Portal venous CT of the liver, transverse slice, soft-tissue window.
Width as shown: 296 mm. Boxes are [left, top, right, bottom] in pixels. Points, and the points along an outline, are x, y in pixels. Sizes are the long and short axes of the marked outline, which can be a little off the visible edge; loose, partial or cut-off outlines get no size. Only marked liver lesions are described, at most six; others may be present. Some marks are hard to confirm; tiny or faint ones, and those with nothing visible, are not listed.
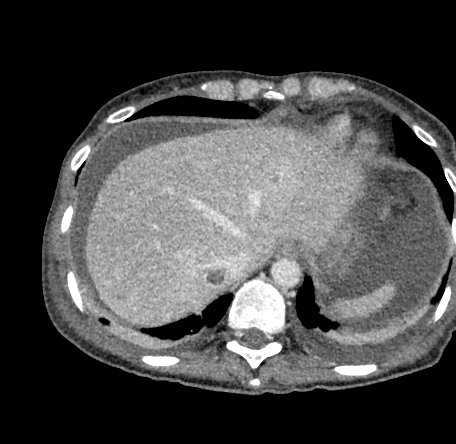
A hypoattenuating, poorly enhancing lesion is seen in the liver; it measures about 1.1 x 0.9 cm on this slice. Its attenuation is about 50 HU; the adjacent liver is about 120 HU. Its margin is well defined. Its edge follows 215,270 219,270 223,274 223,279 219,283 211,283 207,279 208,274.